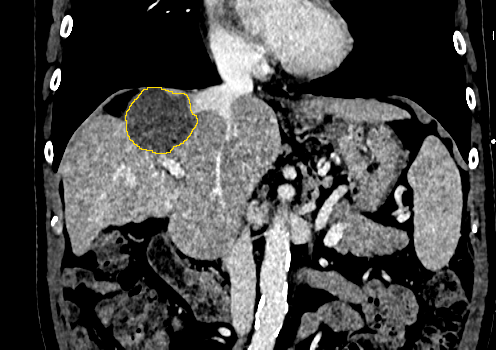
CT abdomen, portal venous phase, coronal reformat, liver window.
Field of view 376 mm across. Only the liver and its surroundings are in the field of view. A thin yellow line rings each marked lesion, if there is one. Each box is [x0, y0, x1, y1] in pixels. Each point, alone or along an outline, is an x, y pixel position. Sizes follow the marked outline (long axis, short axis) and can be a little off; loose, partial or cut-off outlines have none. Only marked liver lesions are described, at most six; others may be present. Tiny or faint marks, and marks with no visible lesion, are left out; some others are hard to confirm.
FINDINGS: A poorly enhancing, hypoattenuating lesion is seen in the right lobe, abutting the liver capsule; it measures about 54 by 49 mm on this plane. Its attenuation is about 50 HU; the adjacent liver is about 105 HU.
IMPRESSION: Poorly enhancing, hypoattenuating lesion in the right lobe, up to 5.4 cm here.